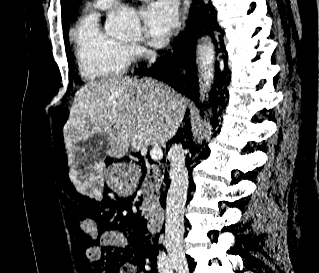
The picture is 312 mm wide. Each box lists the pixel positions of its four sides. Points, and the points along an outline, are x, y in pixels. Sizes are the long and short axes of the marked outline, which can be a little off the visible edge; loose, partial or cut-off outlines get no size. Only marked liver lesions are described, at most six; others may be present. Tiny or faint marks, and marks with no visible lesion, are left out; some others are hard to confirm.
Abdominal CT, portal venous phase, sagittal reconstruction, narrow liver window (level 60, width 160 HU).
Findings: This plane shows at least two marked areas that join into one lesion outside it. (1a) Poorly enhancing, hypoattenuating part in the left liver lobe, at (90, 153). (1b) Slightly hypoattenuating part in the left liver lobe, at (70, 131). Part 1a measures about 40 HU against about 75 HU in the liver around it.